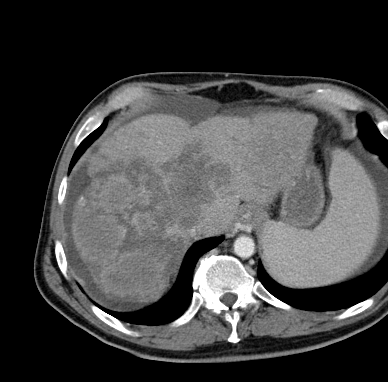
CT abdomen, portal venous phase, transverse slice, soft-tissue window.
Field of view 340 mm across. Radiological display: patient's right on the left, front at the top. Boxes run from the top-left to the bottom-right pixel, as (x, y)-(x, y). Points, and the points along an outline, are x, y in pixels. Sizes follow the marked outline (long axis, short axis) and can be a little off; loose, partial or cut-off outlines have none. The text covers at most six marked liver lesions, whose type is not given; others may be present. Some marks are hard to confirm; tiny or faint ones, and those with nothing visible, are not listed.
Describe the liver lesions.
A large lobulated hypoattenuating lesion is seen in the liver.
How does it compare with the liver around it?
It is hypoattenuating to the liver parenchyma by about 30 HU (50 versus 80 HU). It may consist of adjoining lesions.
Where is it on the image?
Position: (193, 178).